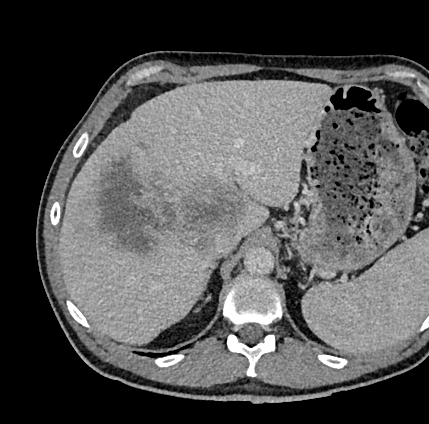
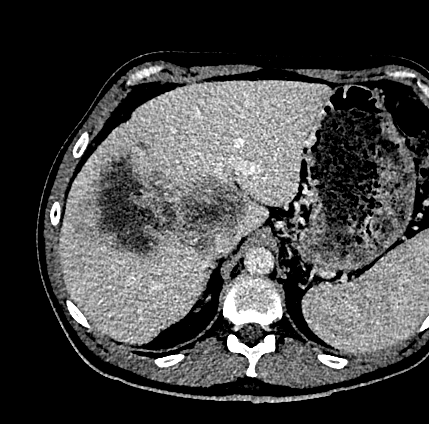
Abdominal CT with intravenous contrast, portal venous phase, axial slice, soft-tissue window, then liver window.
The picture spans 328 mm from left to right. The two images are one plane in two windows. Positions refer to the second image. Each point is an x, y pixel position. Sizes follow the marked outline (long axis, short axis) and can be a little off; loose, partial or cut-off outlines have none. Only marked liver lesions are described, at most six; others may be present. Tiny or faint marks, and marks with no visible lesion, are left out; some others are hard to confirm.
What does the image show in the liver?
There is a lobulated hypoattenuating lesion in the liver, measuring about 118 x 74 mm overall.
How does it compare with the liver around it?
It measures about 50 HU against about 90 HU in the liver around it. It is partially enhancing, ranging from about 15 to 80 HU. It could be a cluster of lesions or two adjacent lesions that have merged.